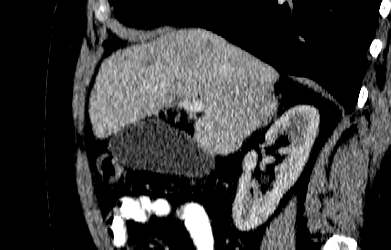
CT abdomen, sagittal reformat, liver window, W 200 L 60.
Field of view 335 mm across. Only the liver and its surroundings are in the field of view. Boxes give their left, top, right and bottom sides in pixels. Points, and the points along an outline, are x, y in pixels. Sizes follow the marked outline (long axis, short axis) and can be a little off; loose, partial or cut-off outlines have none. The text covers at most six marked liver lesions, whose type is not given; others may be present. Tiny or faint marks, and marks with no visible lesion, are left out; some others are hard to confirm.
On this image: There is a hypoattenuating lesion in the liver, measuring about 5 mm. At this size it is too small to characterize. It lies within left=145, top=61, right=150, bottom=64.
Conclusion: Hypoattenuating lesion, 5 mm, in the liver.